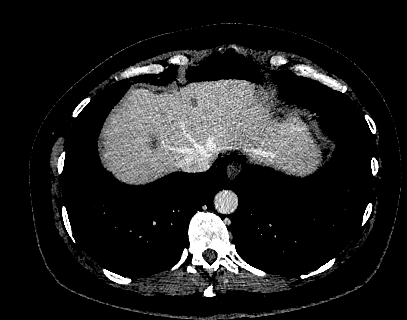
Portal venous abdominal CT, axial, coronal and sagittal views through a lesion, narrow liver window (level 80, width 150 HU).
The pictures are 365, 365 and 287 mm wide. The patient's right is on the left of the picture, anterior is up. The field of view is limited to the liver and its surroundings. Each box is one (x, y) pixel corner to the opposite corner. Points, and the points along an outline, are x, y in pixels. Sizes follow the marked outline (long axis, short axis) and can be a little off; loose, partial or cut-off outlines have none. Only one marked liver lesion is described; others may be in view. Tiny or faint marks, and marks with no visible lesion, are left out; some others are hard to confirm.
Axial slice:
Hypoattenuating lesion in the liver, about 1.4 x 1.1 cm. Its attenuation is about 65 HU; the adjacent liver is about 95 HU. Location on the image: (148, 135) to (159, 149).
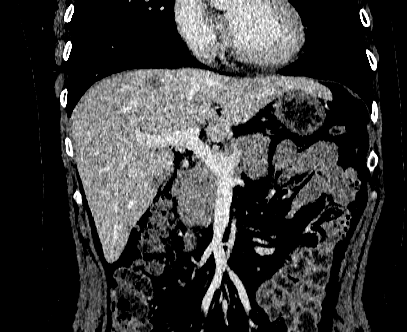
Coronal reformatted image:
1.3 x 1.1 cm. Location on the image: (148, 74) to (159, 87).
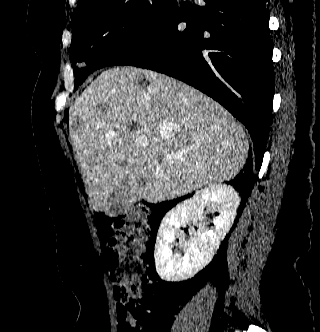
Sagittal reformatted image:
1.4 x 1.2 cm. It lies within (135, 74) to (149, 87).
Summary: The lesion is 1.1 x 1.3 x 1.3 cm in extent (transverse x anteroposterior x craniocaudal), about 0.97 mL.